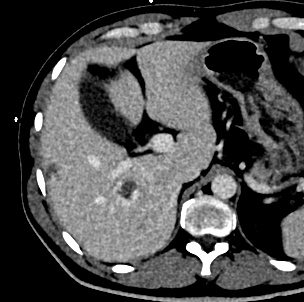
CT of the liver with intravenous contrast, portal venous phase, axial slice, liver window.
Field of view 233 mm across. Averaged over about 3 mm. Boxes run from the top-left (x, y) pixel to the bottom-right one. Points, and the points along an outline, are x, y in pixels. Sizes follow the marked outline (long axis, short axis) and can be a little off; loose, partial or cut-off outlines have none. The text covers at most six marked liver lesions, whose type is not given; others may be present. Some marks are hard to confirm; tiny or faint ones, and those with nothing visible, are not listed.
{"findings": "This slice shows two marked liver lesions. (1) Poorly enhancing, hypoattenuating focal lesion, in the right liver lobe, at (126, 190). (2) Hypoattenuating focal lesion, 1.2 x 1.0 cm, in the right lobe, within (46, 164) to (58, 177).", "appearance": "Lesion 1's attenuation is about 55 HU; the adjacent liver is about 120 HU. It is well circumscribed.", "impression": "Multiple liver lesions in the right lobe."}